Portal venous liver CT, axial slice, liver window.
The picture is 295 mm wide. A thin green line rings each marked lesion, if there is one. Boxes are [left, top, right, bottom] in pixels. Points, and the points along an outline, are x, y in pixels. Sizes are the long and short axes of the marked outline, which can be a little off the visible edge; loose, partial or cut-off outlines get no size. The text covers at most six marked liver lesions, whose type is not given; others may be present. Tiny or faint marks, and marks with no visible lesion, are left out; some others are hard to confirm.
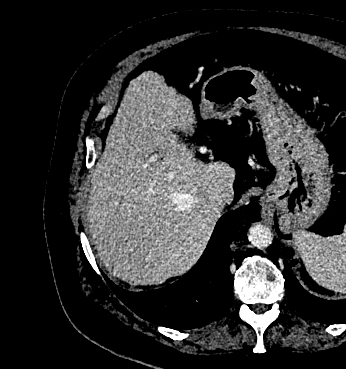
No liver lesion is outlined on this slice. Liver attenuation is about 95 HU.